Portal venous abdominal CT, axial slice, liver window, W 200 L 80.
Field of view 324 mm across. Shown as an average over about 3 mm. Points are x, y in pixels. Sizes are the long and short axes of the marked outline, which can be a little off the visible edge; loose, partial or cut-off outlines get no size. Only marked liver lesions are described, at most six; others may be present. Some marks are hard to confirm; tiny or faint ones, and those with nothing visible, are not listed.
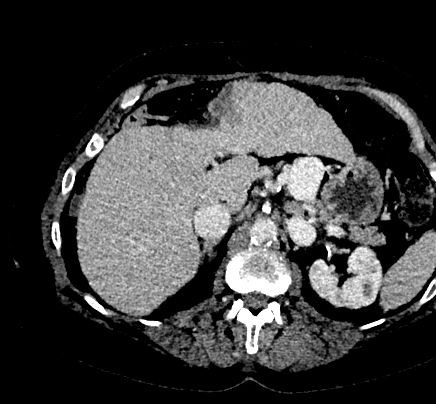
Hypoattenuating focal lesion in the left liver lobe. Its attenuation is about 65 HU; the adjacent liver is about 100 HU. Location on the image: (224, 106).